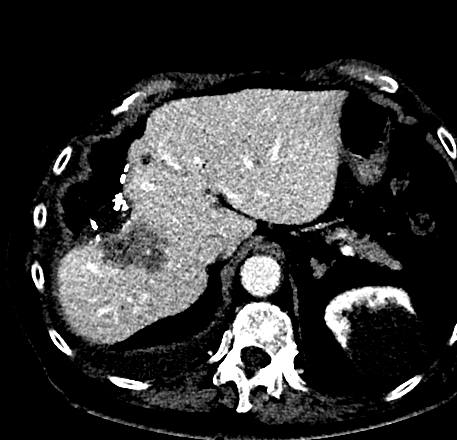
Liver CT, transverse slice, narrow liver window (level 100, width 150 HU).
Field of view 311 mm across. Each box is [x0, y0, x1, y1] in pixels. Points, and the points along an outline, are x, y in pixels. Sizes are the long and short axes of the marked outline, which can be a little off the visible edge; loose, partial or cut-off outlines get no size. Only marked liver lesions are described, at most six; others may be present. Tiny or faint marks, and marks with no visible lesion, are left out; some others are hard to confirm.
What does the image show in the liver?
Two focal liver lesions are marked on this slice. (1) Hypoattenuating mass lesion in the right lobe, at (139, 246). (2) Hypoattenuating focal lesion, 7 mm, in the liver, within [141, 155, 150, 164]. At this size, lesion 2 is too small to characterize.
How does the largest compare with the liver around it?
Lesion 1 measures about 80 HU against about 125 HU in the liver around it. It is heterogeneous, ranging from about 50 to 105 HU.